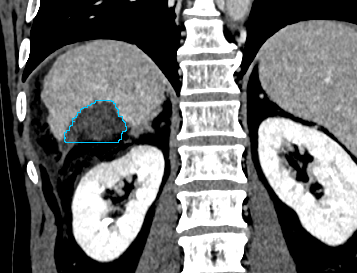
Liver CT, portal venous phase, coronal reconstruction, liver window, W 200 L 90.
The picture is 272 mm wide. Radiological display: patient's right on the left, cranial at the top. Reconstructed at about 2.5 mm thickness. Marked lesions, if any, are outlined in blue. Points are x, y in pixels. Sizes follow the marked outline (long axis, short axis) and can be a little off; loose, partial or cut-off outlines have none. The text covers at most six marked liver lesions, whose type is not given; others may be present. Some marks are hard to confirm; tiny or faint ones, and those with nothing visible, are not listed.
Hypoattenuating, poorly enhancing mass in the right lobe, abutting the liver capsule, about 47 x 32 mm. It is hypoattenuating to the liver parenchyma by about 70 HU (45 versus 115 HU). Its margin is well defined.